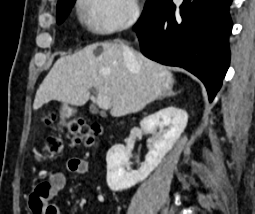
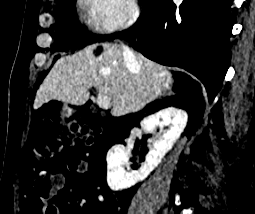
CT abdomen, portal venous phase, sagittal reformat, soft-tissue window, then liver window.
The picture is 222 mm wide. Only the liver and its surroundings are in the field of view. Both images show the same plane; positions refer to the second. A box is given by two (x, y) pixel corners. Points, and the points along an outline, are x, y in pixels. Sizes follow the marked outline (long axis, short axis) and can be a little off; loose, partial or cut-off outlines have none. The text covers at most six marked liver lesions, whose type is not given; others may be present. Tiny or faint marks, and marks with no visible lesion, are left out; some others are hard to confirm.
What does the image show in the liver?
There is a hypoattenuating lesion in the liver, measuring about 11 x 9 mm.
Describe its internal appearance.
It is hypoattenuating to the liver parenchyma by about 100 HU (0 versus 100 HU). It is well circumscribed.
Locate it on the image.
Location on the image: (93, 45)-(103, 56).